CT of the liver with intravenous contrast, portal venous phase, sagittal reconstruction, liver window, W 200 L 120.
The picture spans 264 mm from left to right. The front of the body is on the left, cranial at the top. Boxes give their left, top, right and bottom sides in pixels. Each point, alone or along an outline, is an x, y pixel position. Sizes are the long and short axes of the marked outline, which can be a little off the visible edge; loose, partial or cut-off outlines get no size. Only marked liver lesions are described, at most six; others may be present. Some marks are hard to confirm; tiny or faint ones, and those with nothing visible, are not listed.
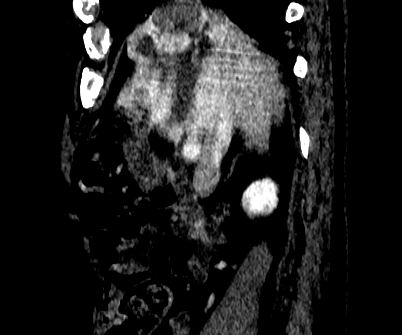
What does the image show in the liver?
This plane shows two marked areas that join into one lesion outside it. (1a) Large lobulated heterogeneously enhancing part in the liver, at (179, 63). (1b) Hyperattenuating part, in the liver, at (172, 134).
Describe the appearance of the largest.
Part 1a ranges from about 45 to 175 HU. It could be a cluster of lesions or two adjacent lesions that have merged.